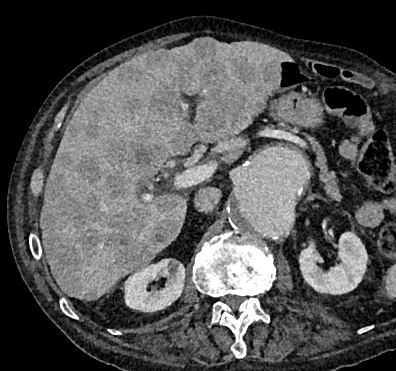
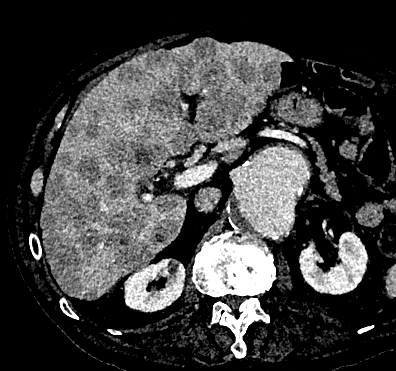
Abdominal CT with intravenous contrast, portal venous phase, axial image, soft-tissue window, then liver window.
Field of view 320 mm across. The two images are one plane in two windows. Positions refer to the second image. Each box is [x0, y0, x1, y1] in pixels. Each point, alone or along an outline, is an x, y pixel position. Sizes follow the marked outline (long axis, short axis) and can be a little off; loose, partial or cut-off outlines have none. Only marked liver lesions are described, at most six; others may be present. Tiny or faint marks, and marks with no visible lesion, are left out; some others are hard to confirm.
On this image: This slice shows at least seven marked areas, which belong to at least two liver lesions. (1a) Large hypoattenuating part, in the right hepatic lobe, at (102, 179). (1b) Large faintly hypoattenuating part in the left hepatic lobe, at (225, 105). (1c) 41 by 22 mm hypoattenuating part mainly in the right lobe, subcapsular, outline 164,197 172,197 177,201 178,203 177,218 180,222 180,229 175,238 168,243 156,244 151,241 151,232 153,223 158,216 155,204 158,200. (1d) Hypoattenuating part in the liver, 45 by 16 mm overall, outline 160,51 168,53 169,56 159,66 150,69 145,68 141,77 137,80 125,81 118,76 118,71 123,65 134,64 144,68 145,67 144,59 146,55 149,53. (1e) 25 by 24 mm round hypoattenuating part in the liver, outline 162,88 169,88 173,90 177,96 176,109 171,116 164,116 155,113 149,107 150,100 153,94. (1f) Hypoattenuating part, in the right hepatic lobe, at (93, 115). Part 1a is hypoattenuating to the liver parenchyma by about 20 HU (70 versus 90 HU). It could be a cluster of lesions or two adjacent lesions that have merged.
Conclusion: Multiple liver lesions in both lobes. All are hypoattenuating to the liver.